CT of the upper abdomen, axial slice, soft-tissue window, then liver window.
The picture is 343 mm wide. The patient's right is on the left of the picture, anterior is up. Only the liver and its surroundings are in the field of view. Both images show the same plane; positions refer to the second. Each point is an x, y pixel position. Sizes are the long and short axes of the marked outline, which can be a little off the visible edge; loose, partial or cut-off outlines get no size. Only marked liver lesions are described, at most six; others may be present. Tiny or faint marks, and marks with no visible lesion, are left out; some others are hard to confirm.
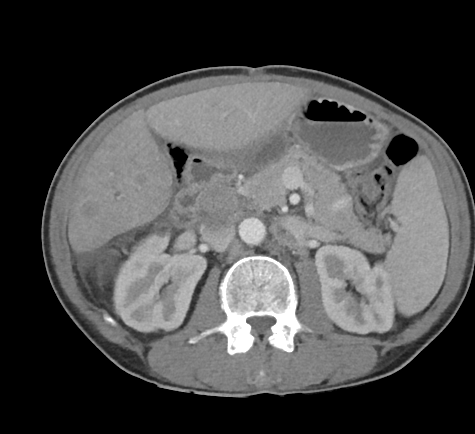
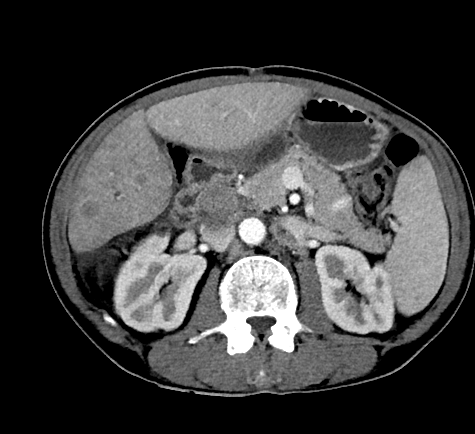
{"findings": "This slice shows a rounded mildly hypoattenuating focal lesion in the right lobe, about 1.2 x 1.1 cm.", "appearance": "It is hypoattenuating to the liver parenchyma by about 10 HU (60 versus 70 HU).", "position": "(89, 210).", "impression": "Rounded mildly hypoattenuating focal lesion in the right lobe, 1.2 cm on this slice."}